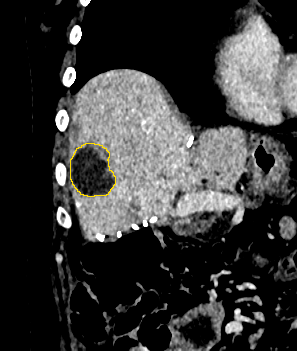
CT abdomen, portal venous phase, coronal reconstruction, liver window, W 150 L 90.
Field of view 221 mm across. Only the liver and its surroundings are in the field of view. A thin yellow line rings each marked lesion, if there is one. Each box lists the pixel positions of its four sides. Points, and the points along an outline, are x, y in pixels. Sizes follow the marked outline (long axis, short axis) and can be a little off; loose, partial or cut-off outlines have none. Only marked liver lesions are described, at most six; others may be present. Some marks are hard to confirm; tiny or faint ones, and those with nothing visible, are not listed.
FINDINGS: This plane shows an ovoid hypoattenuating mass in the right liver lobe, about 40 by 30 mm. It is hypoattenuating to the liver parenchyma by about 75 HU (35 versus 110 HU). It is well defined.
IMPRESSION: Ovoid hypoattenuating mass, 4.0 cm, in the right liver lobe.